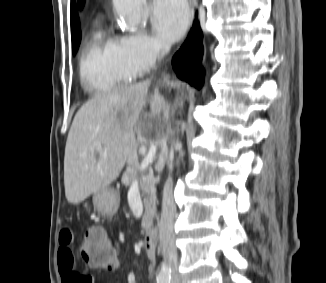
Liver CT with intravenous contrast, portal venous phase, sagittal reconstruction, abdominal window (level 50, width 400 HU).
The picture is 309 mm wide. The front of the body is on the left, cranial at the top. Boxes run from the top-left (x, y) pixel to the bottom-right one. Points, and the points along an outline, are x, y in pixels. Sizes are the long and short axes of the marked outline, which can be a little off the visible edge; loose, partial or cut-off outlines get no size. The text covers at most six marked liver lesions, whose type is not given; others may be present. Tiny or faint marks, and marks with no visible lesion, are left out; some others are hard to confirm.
Two marked liver lesions are seen on this plane. (1) 2.9 x 2.4 cm round poorly enhancing, hypoattenuating lesion in the liver, within (138, 114) to (163, 140). (2) Hypoattenuating lesion, in the left liver lobe, at (123, 116). Lesion 1 is hypoattenuating to the liver parenchyma by about 60 HU (40 versus 100 HU).